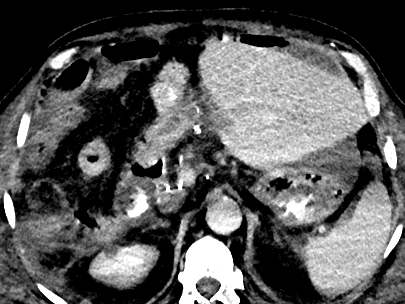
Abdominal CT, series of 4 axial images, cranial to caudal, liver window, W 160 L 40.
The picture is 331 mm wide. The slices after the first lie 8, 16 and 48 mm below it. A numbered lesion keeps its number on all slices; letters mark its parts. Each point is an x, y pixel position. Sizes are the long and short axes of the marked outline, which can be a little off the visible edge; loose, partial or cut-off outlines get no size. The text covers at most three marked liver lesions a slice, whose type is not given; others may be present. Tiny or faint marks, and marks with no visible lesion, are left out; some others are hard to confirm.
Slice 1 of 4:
(1) Lesion in the liver. It lies at (223, 125).
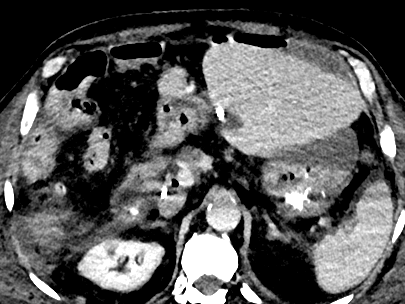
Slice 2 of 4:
(1) This slice shows an oval lesion in the liver, about 21 x 16 mm.
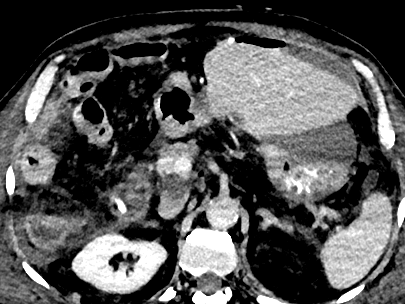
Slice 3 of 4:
(1) Focal lesion in the liver. Position: (236, 121).
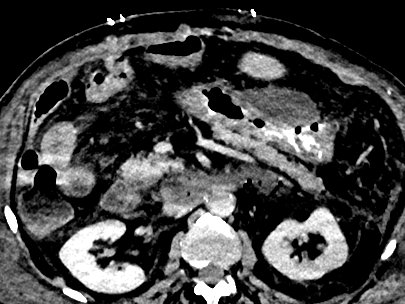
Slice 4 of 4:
No liver lesion is outlined on this slice.
Impression: The scan holds one marked liver lesion.